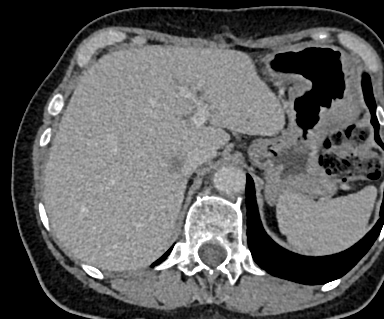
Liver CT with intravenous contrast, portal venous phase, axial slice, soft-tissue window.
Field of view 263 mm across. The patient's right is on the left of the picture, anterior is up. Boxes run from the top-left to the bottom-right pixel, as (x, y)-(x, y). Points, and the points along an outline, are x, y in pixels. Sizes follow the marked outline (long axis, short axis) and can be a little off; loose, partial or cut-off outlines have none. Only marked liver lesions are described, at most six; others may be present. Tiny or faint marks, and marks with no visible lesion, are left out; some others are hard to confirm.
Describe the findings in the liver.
A hypoattenuating, poorly enhancing focal lesion is seen in the liver; it measures about 1.3 x 1.2 cm on this slice.
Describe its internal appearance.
It measures about 50 HU against about 90 HU in the liver around it.
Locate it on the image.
Its edge follows (172, 157) (177, 157) (183, 160) (184, 164) (180, 172) (172, 173) (168, 171) (167, 164) (169, 159).